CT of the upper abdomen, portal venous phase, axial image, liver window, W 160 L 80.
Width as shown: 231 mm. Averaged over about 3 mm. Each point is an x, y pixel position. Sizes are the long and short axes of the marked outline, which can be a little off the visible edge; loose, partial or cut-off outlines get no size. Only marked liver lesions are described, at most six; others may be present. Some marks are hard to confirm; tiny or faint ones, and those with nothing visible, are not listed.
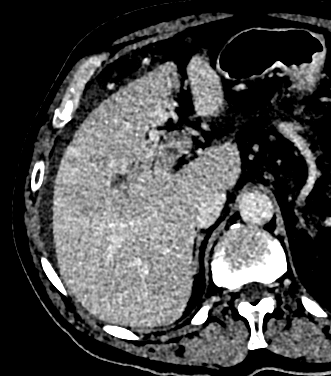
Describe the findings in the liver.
This slice shows two marked areas that join into one lesion outside it. (1a) Part in the right hepatic lobe, at (126, 202). This slice passes near its lower end. (1b) Faintly hypoattenuating part in the right liver lobe, at (85, 207). This slice passes near its lower end.